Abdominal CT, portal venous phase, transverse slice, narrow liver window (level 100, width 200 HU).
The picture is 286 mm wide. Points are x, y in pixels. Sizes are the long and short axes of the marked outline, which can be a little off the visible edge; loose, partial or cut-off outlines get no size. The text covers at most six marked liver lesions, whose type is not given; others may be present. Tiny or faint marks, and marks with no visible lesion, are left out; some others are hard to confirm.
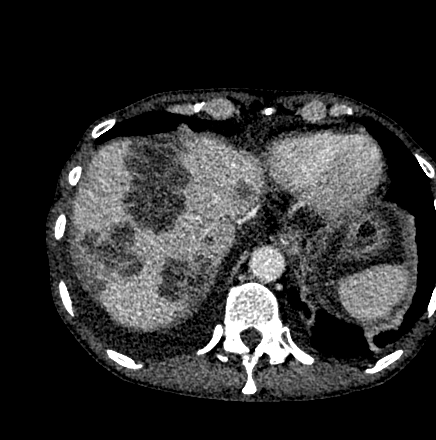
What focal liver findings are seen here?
This slice shows four marked areas, which belong to three liver lesions. (1a) Poorly enhancing, hypoattenuating part mainly in the right lobe, 99 x 46 mm overall, at (156, 198). (1b) Rounded hypoattenuating part, 38 x 33 mm, mostly in the right hepatic lobe, at (181, 281). (2) 15 x 13 mm rounded hypoattenuating lesion in the liver, at (245, 192). (3) Hypoattenuating lesion in the liver, at (208, 238).
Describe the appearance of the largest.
Part 1a's attenuation is about 55 HU; the adjacent liver is about 115 HU. It may consist of adjoining lesions. It is well circumscribed.